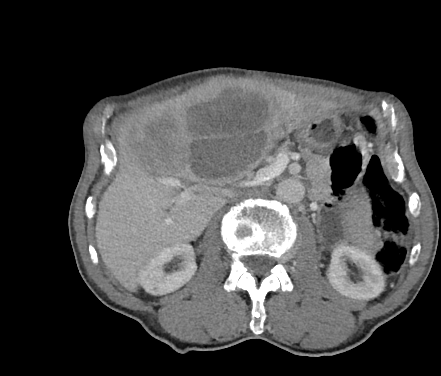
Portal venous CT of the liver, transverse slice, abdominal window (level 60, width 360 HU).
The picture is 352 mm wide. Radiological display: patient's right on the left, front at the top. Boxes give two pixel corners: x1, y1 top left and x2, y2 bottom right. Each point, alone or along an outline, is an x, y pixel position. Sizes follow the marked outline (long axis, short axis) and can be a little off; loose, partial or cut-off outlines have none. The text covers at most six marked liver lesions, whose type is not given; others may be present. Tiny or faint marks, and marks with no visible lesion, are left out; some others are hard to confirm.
- Findings: This slice shows a hypoattenuating, poorly enhancing mass in the liver, about 121 x 65 mm.
- Appearance: Its attenuation is about 45 HU; the adjacent liver is about 85 HU.
- Position: It lies within x1=126 y1=87 x2=270 y2=180.
- Impression: Hypoattenuating, poorly enhancing mass, 12.1 cm, in the liver.